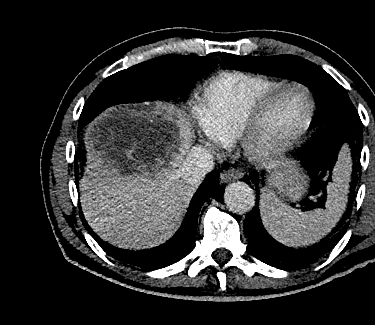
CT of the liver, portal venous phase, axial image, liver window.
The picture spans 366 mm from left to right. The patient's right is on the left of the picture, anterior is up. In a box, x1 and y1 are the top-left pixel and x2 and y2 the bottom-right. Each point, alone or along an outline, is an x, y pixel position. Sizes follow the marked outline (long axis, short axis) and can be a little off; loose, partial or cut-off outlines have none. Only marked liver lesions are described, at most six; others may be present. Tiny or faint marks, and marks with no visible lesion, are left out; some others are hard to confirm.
There is a large hypoattenuating, poorly enhancing lesion mainly in the right lobe, abutting the liver capsule. Its attenuation is about 40 HU; the adjacent liver is about 85 HU. Position: (150, 136).